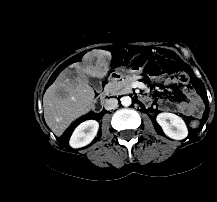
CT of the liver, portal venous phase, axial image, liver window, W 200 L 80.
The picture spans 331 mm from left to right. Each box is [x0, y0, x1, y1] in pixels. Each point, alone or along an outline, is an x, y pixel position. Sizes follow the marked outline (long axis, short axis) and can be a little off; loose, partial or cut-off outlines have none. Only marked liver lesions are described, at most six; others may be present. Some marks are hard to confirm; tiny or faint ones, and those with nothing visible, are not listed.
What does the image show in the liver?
This slice shows a large hypoattenuating mass lesion mostly in the right hepatic lobe.
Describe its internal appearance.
Its attenuation is about 70 HU; the adjacent liver is about 90 HU. It may consist of adjoining lesions.
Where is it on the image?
Position: (71, 78).